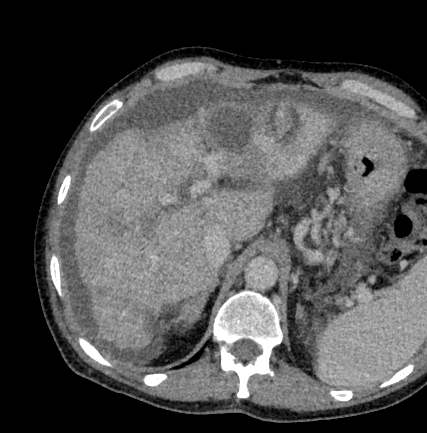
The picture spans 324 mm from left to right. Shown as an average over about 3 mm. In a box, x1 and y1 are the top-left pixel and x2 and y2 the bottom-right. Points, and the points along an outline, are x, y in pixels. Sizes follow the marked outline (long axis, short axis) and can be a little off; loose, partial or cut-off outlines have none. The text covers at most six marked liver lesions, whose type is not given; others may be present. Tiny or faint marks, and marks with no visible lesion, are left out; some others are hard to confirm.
Liver CT, axial slice, abdominal window (level 60, width 360 HU).
{"findings": "Two focal liver lesions are marked on this slice. (1) 39 x 34 mm round hypoattenuating mass lesion in the left lobe, within x1=205 y1=106 x2=253 y2=152. (2) 32 x 27 mm round hypoattenuating mass lesion in the left lobe, within x1=267 y1=104 x2=301 y2=145.", "appearance": "Lesion 1's attenuation is about 25 HU; the adjacent liver is about 70 HU.", "impression": "Multiple liver lesions in the left lobe, up to 3.9 cm here."}